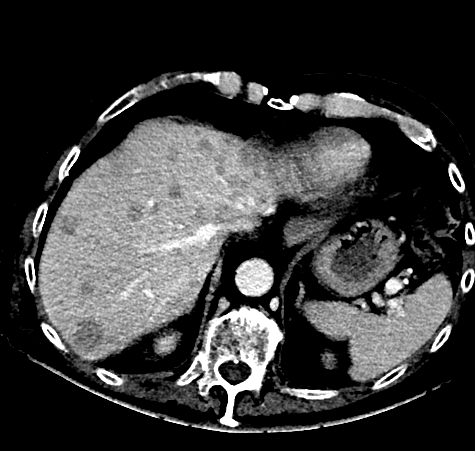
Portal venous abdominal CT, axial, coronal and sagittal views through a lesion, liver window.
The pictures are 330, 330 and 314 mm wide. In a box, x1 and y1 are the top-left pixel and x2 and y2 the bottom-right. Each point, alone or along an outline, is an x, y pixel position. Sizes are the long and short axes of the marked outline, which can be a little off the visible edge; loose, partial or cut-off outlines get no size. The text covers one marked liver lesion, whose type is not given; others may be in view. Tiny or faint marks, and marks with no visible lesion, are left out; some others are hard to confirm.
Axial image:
Round hypoattenuating lesion in the right hepatic lobe, toward the back, about 2.4 x 2.0 cm. It is hypoattenuating to the liver parenchyma by about 25 HU (75 versus 100 HU). Position: x1=73 y1=319 x2=103 y2=352.
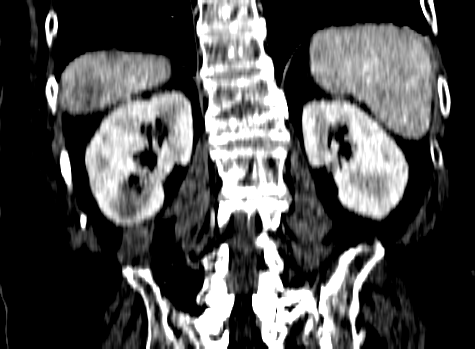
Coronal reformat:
2.7 x 2.2 cm. Position: x1=73 y1=72 x2=103 y2=107.
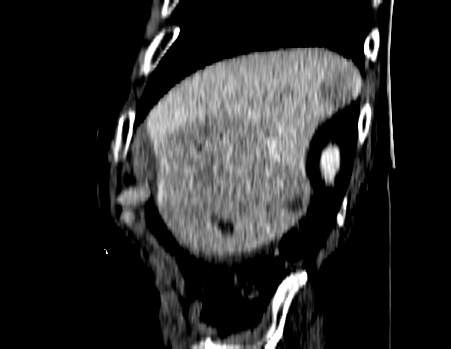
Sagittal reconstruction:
2.7 x 2.4 cm. It lies within x1=319 y1=72 x2=352 y2=107.
Impression: The lesion spans 22 mm transverse, 24 mm anteroposterior and 25 mm craniocaudal, volume about 6.5 mL.